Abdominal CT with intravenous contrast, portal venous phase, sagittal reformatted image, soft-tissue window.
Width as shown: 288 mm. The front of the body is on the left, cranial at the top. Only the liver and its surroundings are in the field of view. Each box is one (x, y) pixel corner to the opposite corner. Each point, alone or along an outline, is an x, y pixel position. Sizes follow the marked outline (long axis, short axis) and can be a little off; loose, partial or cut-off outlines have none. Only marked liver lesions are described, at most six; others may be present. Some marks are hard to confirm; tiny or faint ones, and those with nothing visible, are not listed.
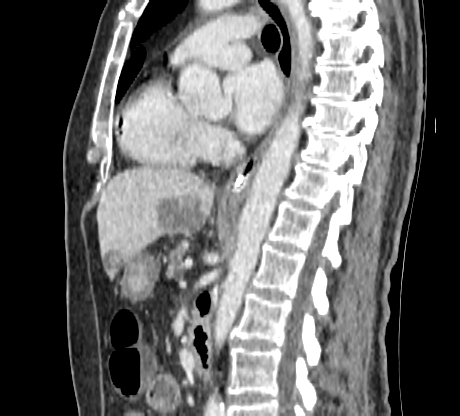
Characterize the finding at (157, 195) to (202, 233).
Rounded hypoattenuating lesion in the liver, subcapsular, about 30 x 27 mm. Its attenuation is about 50 HU; the adjacent liver is about 135 HU. It enhances only in part, measuring from about 30 to 85 HU. It is well defined.
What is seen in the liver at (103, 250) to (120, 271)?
Hypoattenuating lesion in the left hepatic lobe, about 14 x 11 mm. Its attenuation is about 75 HU; the adjacent liver is about 140 HU.